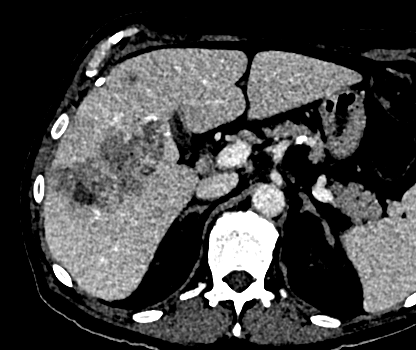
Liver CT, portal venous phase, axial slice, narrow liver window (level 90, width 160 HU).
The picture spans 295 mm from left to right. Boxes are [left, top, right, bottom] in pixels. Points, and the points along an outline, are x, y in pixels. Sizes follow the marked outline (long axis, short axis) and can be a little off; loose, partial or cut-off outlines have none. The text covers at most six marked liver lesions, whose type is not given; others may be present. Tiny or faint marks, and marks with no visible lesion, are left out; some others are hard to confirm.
FINDINGS: This slice shows two marked liver lesions. (1) Hypoattenuating mass lesion, 92 by 49 mm, mostly in the right hepatic lobe, within [51, 120, 167, 210]. (2) Hypoattenuating focal lesion, in the liver, at (131, 78). This slice passes near its lower end. Lesion 1 measures about 75 HU against about 105 HU in the liver around it. It enhances unevenly, from about 40 to 105 HU.
IMPRESSION: Two liver lesions, the largest 9.2 cm on this slice.